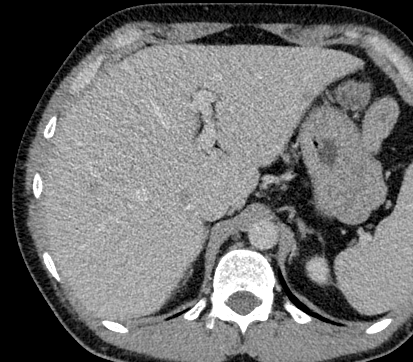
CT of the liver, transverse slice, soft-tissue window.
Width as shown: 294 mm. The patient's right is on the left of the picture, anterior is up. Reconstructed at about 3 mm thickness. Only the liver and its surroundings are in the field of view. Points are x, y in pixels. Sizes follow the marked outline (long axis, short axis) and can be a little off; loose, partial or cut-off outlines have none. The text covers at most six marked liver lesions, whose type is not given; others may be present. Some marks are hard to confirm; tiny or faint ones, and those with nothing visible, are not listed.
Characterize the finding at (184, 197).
Round hypoattenuating lesion in the liver, about 1.0 x 0.9 cm. It is hypoattenuating to the liver parenchyma by about 30 HU (70 versus 100 HU).
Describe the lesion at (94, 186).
Rounded hypoattenuating lesion in the right lobe, about 1.0 x 0.8 cm. Its attenuation is about 75 HU; the adjacent liver is about 100 HU.
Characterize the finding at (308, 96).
Round hypoattenuating focal lesion in the left liver lobe, abutting the liver capsule, about 1.0 x 1.0 cm. Its attenuation is about 65 HU; the adjacent liver is about 95 HU.